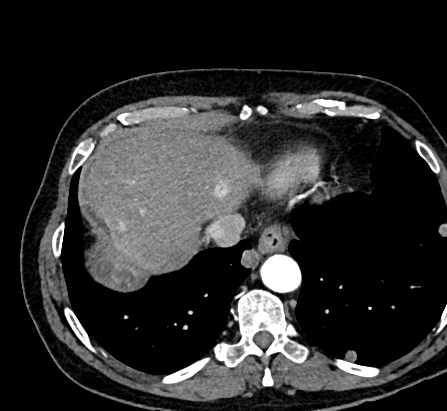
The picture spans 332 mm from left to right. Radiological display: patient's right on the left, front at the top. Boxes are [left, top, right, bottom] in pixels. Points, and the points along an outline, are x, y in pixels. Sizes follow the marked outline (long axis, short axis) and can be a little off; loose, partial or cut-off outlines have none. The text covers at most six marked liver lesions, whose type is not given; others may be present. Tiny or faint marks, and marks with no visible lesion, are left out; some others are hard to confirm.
CT abdomen, axial slice, soft-tissue window, W 360 L 60.
FINDINGS: A hypoattenuating lesion is seen in the right hepatic lobe. Its attenuation is about 35 HU; the adjacent liver is about 70 HU. Location on the image: (104, 270).
Summary: Hypoattenuating lesion in the right hepatic lobe.